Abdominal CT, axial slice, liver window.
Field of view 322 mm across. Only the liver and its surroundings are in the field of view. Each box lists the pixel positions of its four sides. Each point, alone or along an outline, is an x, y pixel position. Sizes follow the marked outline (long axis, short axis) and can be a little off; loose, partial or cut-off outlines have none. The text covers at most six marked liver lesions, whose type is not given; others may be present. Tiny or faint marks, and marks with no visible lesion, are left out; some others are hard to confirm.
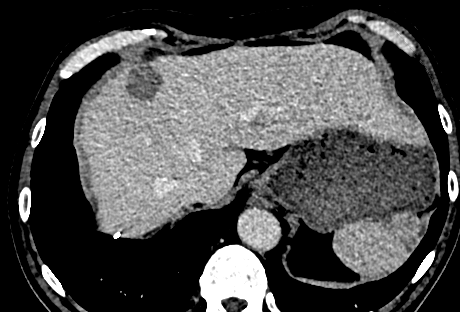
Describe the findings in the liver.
A round hypoattenuating focal lesion is seen in the liver; it measures about 2.7 x 2.6 cm on this slice.
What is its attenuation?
Its attenuation is about 60 HU; the adjacent liver is about 100 HU.
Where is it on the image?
Its outline runs through (139, 64) (149, 65) (161, 76) (162, 79) (159, 90) (150, 100) (141, 100) (131, 96) (125, 87) (129, 71) (134, 66).